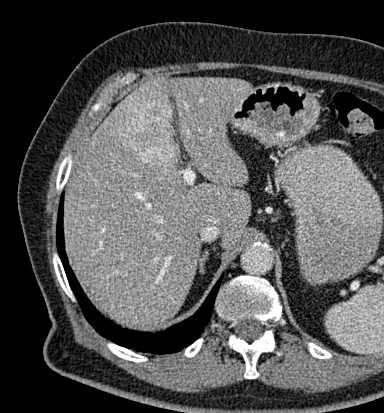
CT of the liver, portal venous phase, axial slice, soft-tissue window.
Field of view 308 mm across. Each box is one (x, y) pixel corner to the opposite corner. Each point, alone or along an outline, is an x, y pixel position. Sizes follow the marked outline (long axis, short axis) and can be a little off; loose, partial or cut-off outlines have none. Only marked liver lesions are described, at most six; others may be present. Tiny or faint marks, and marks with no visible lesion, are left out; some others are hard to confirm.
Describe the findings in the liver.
A hyperattenuating mass is seen in the liver.
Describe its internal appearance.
Its attenuation is about 110 HU; the adjacent liver is about 90 HU.
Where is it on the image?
It lies at (149, 137).